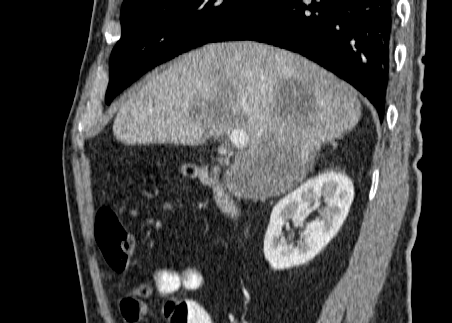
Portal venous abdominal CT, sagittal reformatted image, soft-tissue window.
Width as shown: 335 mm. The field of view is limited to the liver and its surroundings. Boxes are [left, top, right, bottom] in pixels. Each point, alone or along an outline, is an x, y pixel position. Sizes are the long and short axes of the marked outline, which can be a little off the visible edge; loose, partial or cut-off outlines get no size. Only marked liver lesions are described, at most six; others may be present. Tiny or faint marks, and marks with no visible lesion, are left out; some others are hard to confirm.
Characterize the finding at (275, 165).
Poorly enhancing, hypoattenuating lesion in the right lobe, subcapsular, about 98 x 46 mm overall. Its attenuation is about 45 HU; the adjacent liver is about 85 HU. It may consist of adjoining lesions.
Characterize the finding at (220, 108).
Large hypoattenuating lesion mostly in the right hepatic lobe. It measures about 65 HU against about 90 HU in the liver around it.